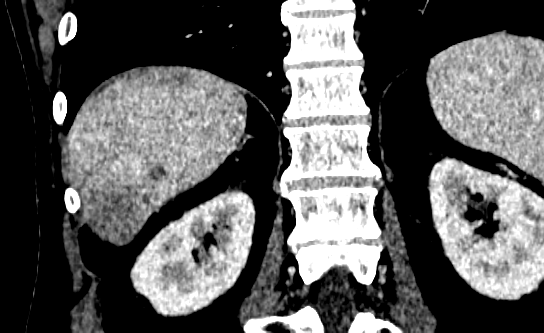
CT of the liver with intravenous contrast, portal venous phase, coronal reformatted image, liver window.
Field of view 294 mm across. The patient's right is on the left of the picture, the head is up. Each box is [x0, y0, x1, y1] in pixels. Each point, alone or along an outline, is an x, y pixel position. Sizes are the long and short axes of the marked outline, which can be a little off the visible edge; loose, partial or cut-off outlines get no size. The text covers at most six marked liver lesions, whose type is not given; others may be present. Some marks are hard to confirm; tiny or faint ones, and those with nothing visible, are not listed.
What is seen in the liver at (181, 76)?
Hypoattenuating lesion in the right liver lobe. This plane passes near its edge. It is hypoattenuating to the liver parenchyma by about 35 HU (65 versus 100 HU).
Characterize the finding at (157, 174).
Poorly enhancing, hypoattenuating focal lesion in the right liver lobe, about 10 x 8 mm. Its attenuation is about 55 HU; the adjacent liver is about 105 HU.
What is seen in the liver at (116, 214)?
Round hypoattenuating lesion in the right hepatic lobe. Only its margin lies in this plane. Its attenuation is about 70 HU; the adjacent liver is about 95 HU.